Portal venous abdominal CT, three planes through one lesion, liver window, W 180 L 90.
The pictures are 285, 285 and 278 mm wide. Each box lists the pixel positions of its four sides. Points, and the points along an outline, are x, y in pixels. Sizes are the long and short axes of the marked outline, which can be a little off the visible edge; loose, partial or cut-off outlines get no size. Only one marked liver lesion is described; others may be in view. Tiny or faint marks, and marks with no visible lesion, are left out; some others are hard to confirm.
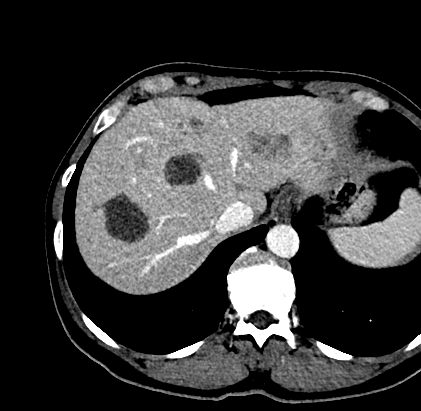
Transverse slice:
An ovoid hypoattenuating focal lesion is seen in the left hepatic lobe; it measures about 2.7 x 1.6 cm on this slice. It measures about 85 HU against about 110 HU in the liver around it. Location on the image: left=252, top=134, right=290, bottom=158.
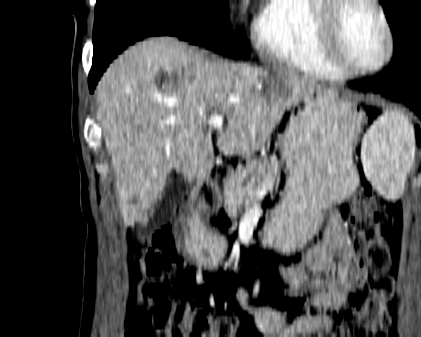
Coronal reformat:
Position: (274, 87).
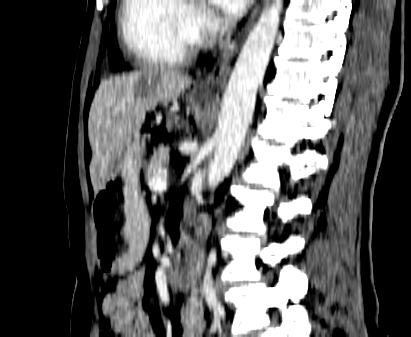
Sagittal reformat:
2.2 x 1.6 cm. It lies within left=134, top=71, right=160, bottom=101.
IMPRESSION: Ovoid hypoattenuating focal lesion in the left hepatic lobe.